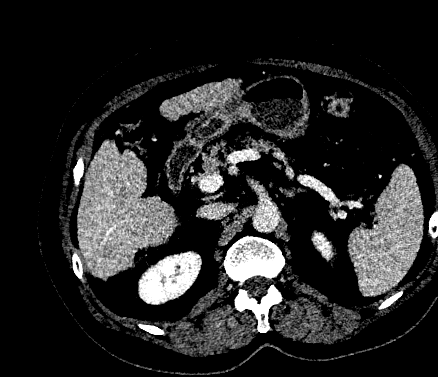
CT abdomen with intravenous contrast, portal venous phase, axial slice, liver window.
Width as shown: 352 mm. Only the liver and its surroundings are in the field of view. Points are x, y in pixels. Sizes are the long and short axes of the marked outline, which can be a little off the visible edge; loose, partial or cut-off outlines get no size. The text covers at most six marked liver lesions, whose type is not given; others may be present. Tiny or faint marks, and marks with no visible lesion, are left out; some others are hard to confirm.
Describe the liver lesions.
There is a hypoattenuating lesion in the right liver lobe, toward the back, measuring about 1.0 x 0.9 cm.
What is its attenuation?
It measures about 95 HU against about 115 HU in the liver around it.
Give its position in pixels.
Location on the image: (107, 251).